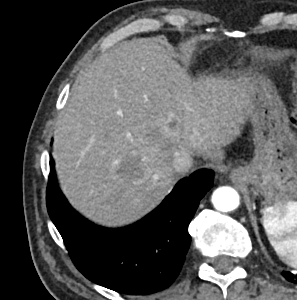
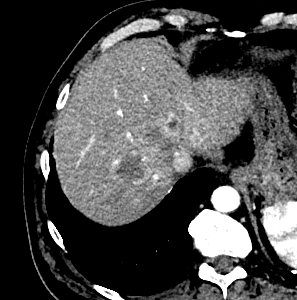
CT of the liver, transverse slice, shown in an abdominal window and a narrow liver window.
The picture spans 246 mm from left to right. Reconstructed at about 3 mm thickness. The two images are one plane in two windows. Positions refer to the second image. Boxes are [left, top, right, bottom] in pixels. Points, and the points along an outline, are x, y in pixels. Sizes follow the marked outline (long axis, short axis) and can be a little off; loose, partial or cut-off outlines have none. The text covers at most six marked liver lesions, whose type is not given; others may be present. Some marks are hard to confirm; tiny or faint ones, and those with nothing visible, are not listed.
FINDINGS: One marked liver lesion appears as three separate parts on this slice. (1a) Round hypoattenuating part, in the right hepatic lobe, at (130, 168). This slice passes near its upper end. (1b) Hypoattenuating part, in the liver, at (154, 134). This slice passes near its upper end. (1c) Hypoattenuating part, in the liver, at (173, 124). This slice passes near its upper end. Part 1a is hypoattenuating to the liver parenchyma by about 30 HU (45 versus 75 HU).